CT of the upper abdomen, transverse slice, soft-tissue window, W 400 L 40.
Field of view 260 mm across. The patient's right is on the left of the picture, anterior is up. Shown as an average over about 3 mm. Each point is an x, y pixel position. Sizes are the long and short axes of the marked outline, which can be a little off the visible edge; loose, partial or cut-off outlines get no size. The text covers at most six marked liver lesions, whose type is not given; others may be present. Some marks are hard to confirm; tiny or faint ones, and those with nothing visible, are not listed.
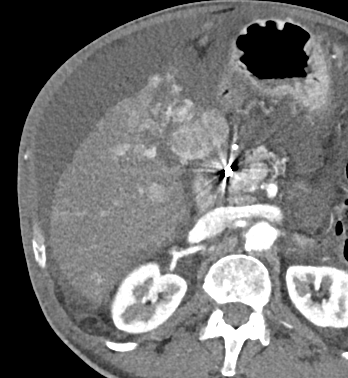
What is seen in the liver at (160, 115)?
Large hyperattenuating lesion in the liver. It is larger on the slices above. It measures about 75 HU against about 35 HU in the liver around it. Its attenuation is heterogeneous, from about 30 to 130 HU.
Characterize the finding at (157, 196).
Hyperattenuating focal lesion in the right hepatic lobe, about 16 x 12 mm. It measures about 100 HU against about 55 HU in the liver around it.